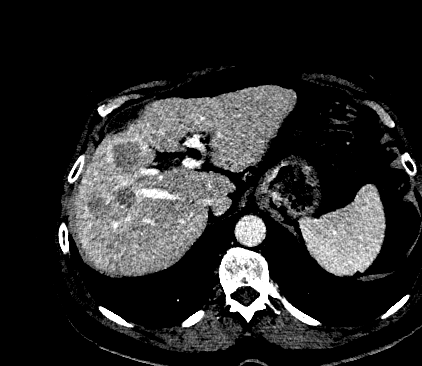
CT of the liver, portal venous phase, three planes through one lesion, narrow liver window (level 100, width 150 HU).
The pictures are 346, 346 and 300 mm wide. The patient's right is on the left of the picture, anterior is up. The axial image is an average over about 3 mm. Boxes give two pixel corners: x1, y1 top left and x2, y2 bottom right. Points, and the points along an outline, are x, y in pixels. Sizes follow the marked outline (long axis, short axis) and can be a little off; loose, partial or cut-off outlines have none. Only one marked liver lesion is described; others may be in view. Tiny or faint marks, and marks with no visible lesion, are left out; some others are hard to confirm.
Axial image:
Rounded hypoattenuating lesion in the liver, about 16 by 15 mm. It measures about 80 HU against about 120 HU in the liver around it. Location on the image: x1=115 y1=188 x2=134 y2=206.
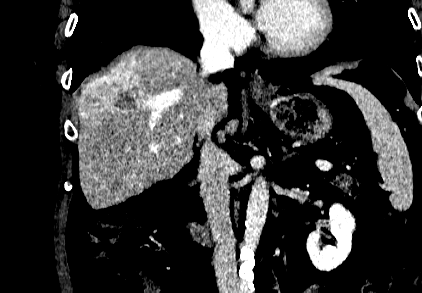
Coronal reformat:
17 by 14 mm. It lies within x1=115 y1=93 x2=134 y2=109.
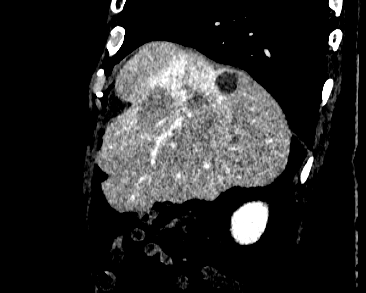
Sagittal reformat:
16 by 13 mm. Its bounding box is x1=188 y1=93 x2=205 y2=109.
Impression: The lesion spans 16 mm transverse, 16 mm anteroposterior and 14 mm craniocaudal, volume about 1.9 mL.